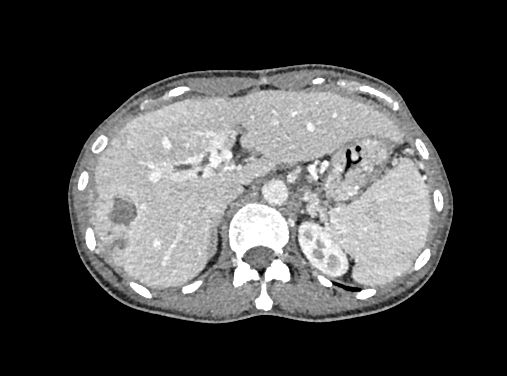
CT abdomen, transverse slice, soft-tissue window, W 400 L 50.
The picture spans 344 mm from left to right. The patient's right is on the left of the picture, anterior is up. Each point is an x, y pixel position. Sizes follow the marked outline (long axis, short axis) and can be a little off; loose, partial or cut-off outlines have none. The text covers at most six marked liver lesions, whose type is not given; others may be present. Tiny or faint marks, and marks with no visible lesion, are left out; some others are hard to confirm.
FINDINGS: Two focal liver lesions are marked on this slice. (1) Rounded hypoattenuating focal lesion, 21 by 20 mm, in the right lobe, at (123, 211). (2) Hypoattenuating lesion in the right liver lobe, posteriorly, at (119, 243). Lesion 1 is hypoattenuating to the liver parenchyma by about 95 HU (60 versus 155 HU).
IMPRESSION: Multiple liver lesions in the right lobe.